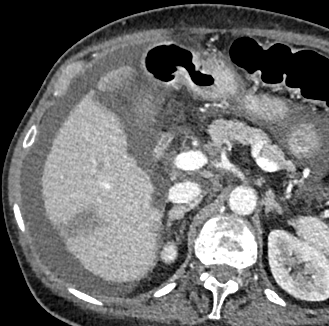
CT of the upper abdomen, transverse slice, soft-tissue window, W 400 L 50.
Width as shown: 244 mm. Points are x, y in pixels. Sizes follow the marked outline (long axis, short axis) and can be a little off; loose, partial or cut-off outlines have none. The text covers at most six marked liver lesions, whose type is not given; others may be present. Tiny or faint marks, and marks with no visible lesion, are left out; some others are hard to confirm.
Findings: A hypoattenuating mass lesion is seen in the right lobe, toward the back; it measures about 33 by 19 mm on this slice. It is hypoattenuating to the liver parenchyma by about 55 HU (65 versus 120 HU).
Conclusion: Hypoattenuating mass lesion in the right lobe, 3.3 cm on this slice.